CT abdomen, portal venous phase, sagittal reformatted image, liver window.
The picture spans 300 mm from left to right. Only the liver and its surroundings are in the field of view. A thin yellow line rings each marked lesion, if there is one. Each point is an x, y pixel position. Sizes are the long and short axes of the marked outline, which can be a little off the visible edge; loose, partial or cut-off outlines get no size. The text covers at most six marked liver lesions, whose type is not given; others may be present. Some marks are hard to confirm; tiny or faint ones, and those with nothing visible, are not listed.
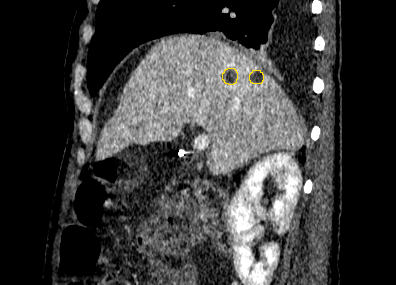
{"findings": "Two focal liver lesions are marked on this plane. (1) 1.2 x 1.1 cm rounded hypoattenuating, poorly enhancing lesion in the right liver lobe, at (230, 75). (2) Round hypoattenuating lesion, 1.0 x 1.0 cm, in the right lobe, posteriorly, at (256, 77).", "appearance": "Lesion 1's attenuation is about 45 HU; the adjacent liver is about 120 HU. It is well circumscribed.", "impression": "Multiple liver lesions in the right lobe, up to 1.2 cm here."}